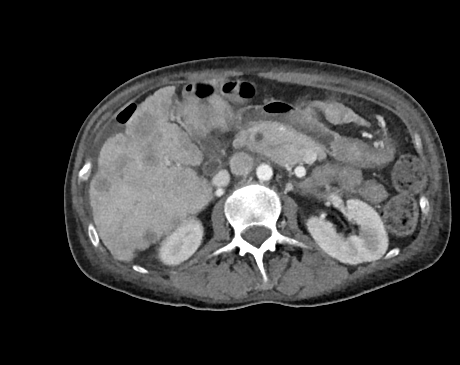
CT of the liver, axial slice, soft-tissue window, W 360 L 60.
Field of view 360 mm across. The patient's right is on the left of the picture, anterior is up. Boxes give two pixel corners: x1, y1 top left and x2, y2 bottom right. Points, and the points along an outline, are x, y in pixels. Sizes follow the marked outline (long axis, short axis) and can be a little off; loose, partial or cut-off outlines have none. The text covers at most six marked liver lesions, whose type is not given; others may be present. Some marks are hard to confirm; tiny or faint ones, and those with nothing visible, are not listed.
Findings: There are at least four marked areas on this slice; they are parts of at least two liver lesions. (1a) Hypoattenuating part, in the right liver lobe, toward the front, at (146, 137). This slice passes near its lower end. (1b) Hypoattenuating part in the right hepatic lobe, at (117, 166). This slice passes near its lower end. (1c) Round hypoattenuating part in the right lobe, at (102, 184). This slice passes near its lower end. (2) Rounded hypoattenuating focal lesion, 11 x 10 mm, in the right liver lobe, toward the back, within x1=143 y1=230 x2=156 y2=242. Part 1a's attenuation is about 80 HU; the adjacent liver is about 100 HU.
Impression: Multiple liver lesions in the right lobe. All are hypoattenuating to the liver.